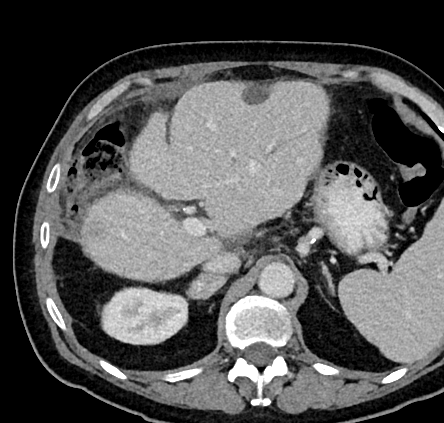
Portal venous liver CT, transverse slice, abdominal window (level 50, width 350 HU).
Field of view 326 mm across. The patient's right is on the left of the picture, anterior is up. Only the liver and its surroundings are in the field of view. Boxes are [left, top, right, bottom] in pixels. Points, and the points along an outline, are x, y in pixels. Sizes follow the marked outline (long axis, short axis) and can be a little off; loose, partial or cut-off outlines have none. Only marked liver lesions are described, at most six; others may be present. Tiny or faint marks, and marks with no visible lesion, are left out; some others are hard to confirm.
Findings: At least two marked liver lesions are seen on this slice. (1) Hypoattenuating lesion, 20 by 17 mm, in the left hepatic lobe, subcapsular, within [242, 82, 268, 104]. (2) Hypoattenuating lesion in the right lobe, at (92, 229). It is larger on the slices above. Lesion 1 is hypoattenuating to the liver parenchyma by about 85 HU (20 versus 105 HU). Its margin is well defined.
Conclusion: Multiple liver lesions in both lobes.